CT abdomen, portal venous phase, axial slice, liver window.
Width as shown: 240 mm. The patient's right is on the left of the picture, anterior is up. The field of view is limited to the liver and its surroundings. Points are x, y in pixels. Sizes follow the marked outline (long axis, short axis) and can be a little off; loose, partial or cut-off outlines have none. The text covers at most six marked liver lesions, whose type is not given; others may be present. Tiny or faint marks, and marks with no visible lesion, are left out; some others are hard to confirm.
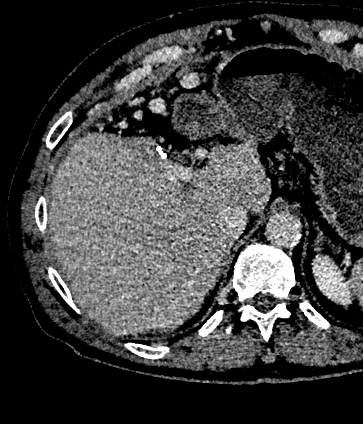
FINDINGS: No liver lesion is outlined on this slice. The liver measures about 95 HU.